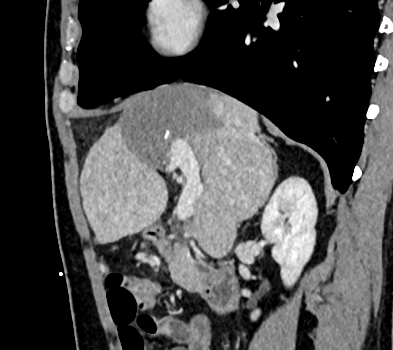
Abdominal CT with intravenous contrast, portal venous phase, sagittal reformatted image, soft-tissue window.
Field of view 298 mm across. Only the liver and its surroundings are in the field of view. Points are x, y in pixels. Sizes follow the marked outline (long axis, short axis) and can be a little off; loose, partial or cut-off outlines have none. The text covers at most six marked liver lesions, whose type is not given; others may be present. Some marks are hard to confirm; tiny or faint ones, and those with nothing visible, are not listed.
Findings: There is a lobulated poorly enhancing, hypoattenuating mass in the liver, subcapsular, measuring about 7.6 x 5.1 cm overall. It is hypoattenuating to the liver parenchyma by about 55 HU (50 versus 105 HU). It may consist of adjoining lesions. It is well circumscribed.
Conclusion: Lobulated poorly enhancing, hypoattenuating mass in the liver, up to 7.6 cm here.